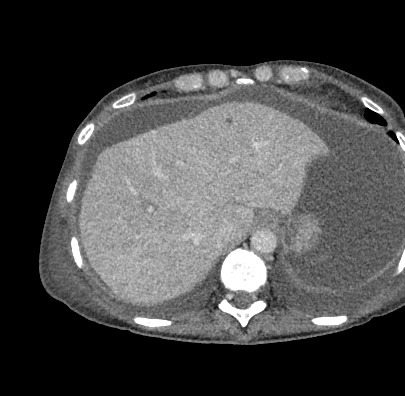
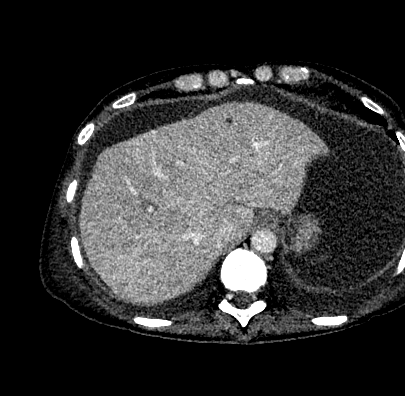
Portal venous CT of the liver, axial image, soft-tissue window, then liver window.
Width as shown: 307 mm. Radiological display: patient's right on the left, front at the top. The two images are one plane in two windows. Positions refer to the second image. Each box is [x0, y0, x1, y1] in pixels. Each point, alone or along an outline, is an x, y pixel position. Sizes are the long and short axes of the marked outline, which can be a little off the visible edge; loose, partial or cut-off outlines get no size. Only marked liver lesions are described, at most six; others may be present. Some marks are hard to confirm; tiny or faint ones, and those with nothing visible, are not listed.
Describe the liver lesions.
A hypoattenuating focal lesion is seen in the left hepatic lobe; it measures about 5 mm on this slice. At this size it is too small to characterize.
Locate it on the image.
Position: [226, 118, 231, 123].